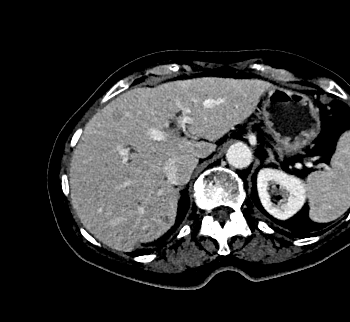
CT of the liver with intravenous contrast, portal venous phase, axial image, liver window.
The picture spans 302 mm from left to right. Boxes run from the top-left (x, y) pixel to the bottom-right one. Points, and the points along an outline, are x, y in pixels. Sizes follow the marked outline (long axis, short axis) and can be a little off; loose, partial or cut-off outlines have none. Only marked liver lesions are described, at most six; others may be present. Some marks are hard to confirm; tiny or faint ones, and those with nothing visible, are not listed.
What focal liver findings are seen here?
There is a hypoattenuating lesion in the right liver lobe, toward the back, measuring about 4 mm. It is too small to characterize.
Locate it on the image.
Its bounding box is (165, 218) to (168, 221).